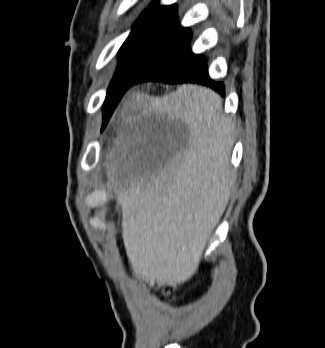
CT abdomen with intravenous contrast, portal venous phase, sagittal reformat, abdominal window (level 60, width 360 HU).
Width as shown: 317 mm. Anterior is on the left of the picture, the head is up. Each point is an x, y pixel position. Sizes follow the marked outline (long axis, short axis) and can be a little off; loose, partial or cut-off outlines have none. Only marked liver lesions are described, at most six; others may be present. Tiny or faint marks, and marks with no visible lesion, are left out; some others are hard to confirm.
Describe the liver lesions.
This plane shows a large poorly enhancing, hypoattenuating lesion in the right hepatic lobe.
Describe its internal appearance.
Its attenuation is about 35 HU; the adjacent liver is about 80 HU.
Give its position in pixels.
It lies at (153, 141).